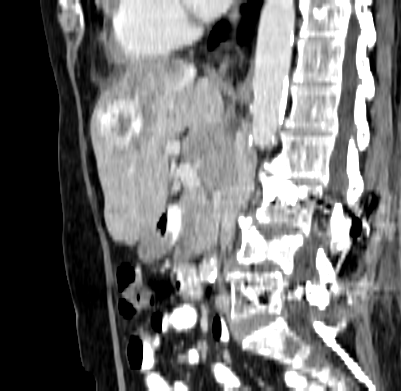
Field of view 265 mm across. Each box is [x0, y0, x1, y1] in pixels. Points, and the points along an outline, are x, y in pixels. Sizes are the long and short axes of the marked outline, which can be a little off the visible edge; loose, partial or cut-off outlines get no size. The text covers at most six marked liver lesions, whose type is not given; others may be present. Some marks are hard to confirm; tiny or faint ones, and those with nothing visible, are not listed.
CT abdomen, portal venous phase, sagittal reformat, abdominal window (level 60, width 360 HU).
Findings: There is a large heterogeneously enhancing mass in the left liver lobe, subcapsular. It ranges from about 75 to 215 HU. It could be a cluster of lesions or two adjacent lesions that have merged. Location on the image: (125, 118).
Impression: Large heterogeneously enhancing mass in the left liver lobe.